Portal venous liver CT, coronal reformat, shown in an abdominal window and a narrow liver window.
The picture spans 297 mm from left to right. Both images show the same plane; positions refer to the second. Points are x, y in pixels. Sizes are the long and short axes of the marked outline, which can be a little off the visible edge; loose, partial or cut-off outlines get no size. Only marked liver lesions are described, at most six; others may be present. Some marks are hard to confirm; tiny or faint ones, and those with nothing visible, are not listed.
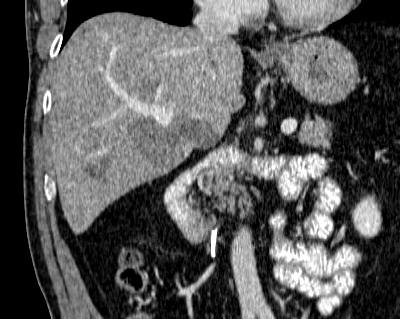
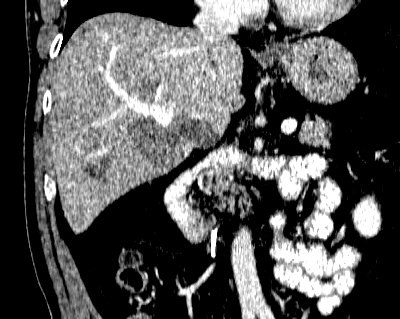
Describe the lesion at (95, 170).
Round hypoattenuating lesion in the right hepatic lobe, about 2.4 x 2.2 cm. Its attenuation is about 40 HU; the adjacent liver is about 85 HU. It enhances only in part, measuring from about 5 to 80 HU.
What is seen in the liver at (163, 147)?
Hypoattenuating mass lesion mainly in the right lobe, abutting the liver capsule. It measures about 50 HU against about 80 HU in the liver around it.
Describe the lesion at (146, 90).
Hypoattenuating, poorly enhancing focal lesion in the right lobe. Only its margin lies in this plane. Its attenuation is about 60 HU; the adjacent liver is about 110 HU.